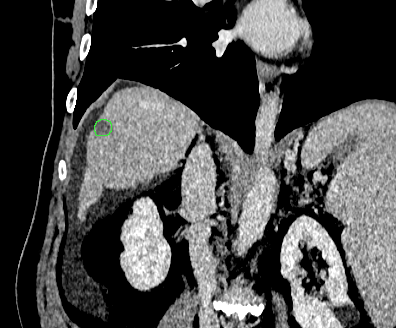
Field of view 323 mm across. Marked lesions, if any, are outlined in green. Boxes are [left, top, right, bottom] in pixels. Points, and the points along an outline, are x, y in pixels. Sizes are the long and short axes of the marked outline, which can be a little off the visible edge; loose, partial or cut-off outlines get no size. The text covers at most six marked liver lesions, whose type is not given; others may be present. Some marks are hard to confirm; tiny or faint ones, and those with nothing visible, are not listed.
Liver CT, coronal reformatted image, liver window, W 180 L 60.
FINDINGS: This plane shows a round hypoattenuating lesion in the liver, about 14 x 13 mm. It is hypoattenuating to the liver parenchyma by about 40 HU (40 versus 80 HU).
Impression: Round hypoattenuating lesion in the liver, up to 1.4 cm here.